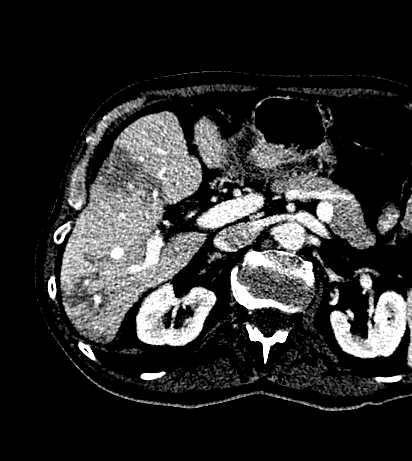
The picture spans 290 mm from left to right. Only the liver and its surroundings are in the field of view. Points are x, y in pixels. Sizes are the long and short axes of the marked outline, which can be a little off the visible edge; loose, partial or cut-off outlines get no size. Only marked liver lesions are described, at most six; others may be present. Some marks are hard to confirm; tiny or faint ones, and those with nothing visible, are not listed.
CT abdomen with intravenous contrast, portal venous phase, axial slice, narrow liver window (level 100, width 150 HU).
On this image: Two focal liver lesions are marked on this slice. (1) Hypoattenuating mass lesion, 43 x 31 mm, in the right hepatic lobe, subcapsular, at (120, 172). (2) Hypoattenuating mass, in the right liver lobe, toward the back, at (84, 298). Lesion 1 measures about 85 HU against about 120 HU in the liver around it.
Impression: Two liver lesions in the right lobe on this slice.